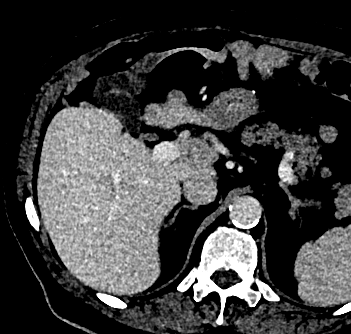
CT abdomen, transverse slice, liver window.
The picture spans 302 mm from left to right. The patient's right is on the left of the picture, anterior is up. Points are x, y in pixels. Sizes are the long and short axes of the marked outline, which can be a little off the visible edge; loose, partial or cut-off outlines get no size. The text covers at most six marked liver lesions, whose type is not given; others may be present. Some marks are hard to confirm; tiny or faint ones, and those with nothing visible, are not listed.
There is a hypoattenuating lesion in the left hepatic lobe. Position: (176, 96).